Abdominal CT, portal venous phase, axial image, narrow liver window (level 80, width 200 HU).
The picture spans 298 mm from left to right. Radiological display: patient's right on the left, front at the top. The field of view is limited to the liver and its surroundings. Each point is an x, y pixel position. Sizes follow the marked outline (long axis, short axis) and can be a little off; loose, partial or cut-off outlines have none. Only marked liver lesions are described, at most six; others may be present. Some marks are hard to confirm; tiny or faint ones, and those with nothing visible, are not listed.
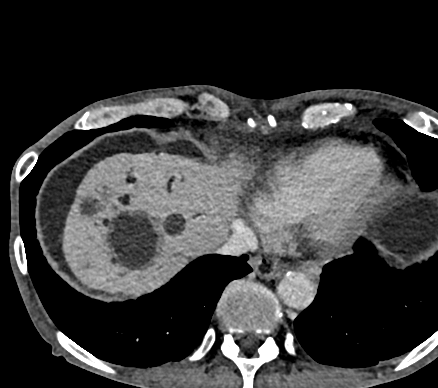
Findings: One marked liver lesion appears as three separate parts on this slice. (1a) 4.2 x 3.6 cm hypoattenuating part in the right liver lobe, at (134, 242). (1b) Poorly enhancing, hypoattenuating part, in the right liver lobe, at (90, 206). (1c) Round hypoattenuating part, 1.6 x 1.4 cm, in the liver, at (174, 224). Part 1a's attenuation is about 30 HU; the adjacent liver is about 95 HU.